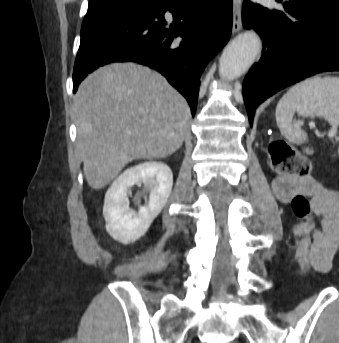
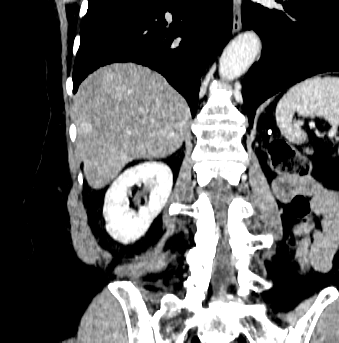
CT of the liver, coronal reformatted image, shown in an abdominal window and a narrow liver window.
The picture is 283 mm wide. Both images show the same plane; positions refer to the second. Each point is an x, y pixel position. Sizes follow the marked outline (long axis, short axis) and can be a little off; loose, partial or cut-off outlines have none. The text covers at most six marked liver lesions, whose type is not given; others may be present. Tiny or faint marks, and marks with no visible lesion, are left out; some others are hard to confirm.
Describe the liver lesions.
Hyperattenuating lesion in the right hepatic lobe, about 9 mm. At this size it is too small to characterize.
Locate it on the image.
Location on the image: (86, 127).